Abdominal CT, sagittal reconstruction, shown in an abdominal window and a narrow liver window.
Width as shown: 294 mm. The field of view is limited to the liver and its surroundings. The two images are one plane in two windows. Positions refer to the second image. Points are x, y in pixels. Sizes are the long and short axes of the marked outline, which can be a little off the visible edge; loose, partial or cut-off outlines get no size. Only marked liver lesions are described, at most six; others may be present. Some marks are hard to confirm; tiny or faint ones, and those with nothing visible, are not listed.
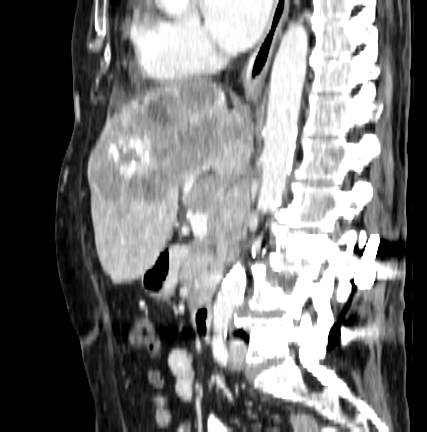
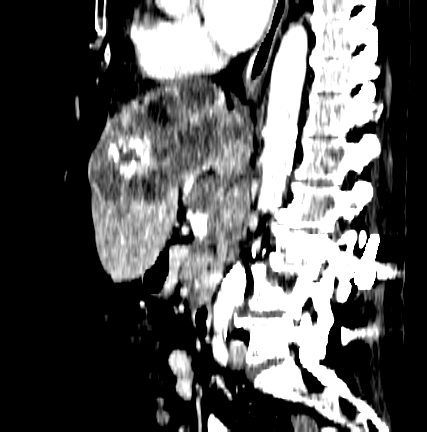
A large lobulated heterogeneous lesion is seen mainly in the left lobe. It is heterogeneous, ranging from about 60 to 180 HU. It may consist of adjoining lesions. Position: (140, 156).